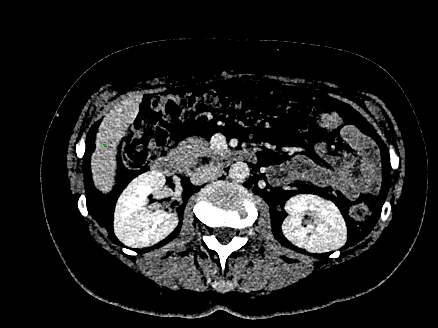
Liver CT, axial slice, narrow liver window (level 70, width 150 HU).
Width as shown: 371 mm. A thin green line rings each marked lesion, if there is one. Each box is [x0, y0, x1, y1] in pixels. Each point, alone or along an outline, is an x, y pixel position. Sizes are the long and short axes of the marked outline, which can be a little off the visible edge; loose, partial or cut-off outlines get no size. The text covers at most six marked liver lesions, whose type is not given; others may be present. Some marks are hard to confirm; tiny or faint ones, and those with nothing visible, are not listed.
Description: There is a hypoattenuating lesion in the right lobe, measuring about 3 mm. At this size it is too small to characterize.
Conclusion: Hypoattenuating lesion in the right lobe, up to 3 mm here.